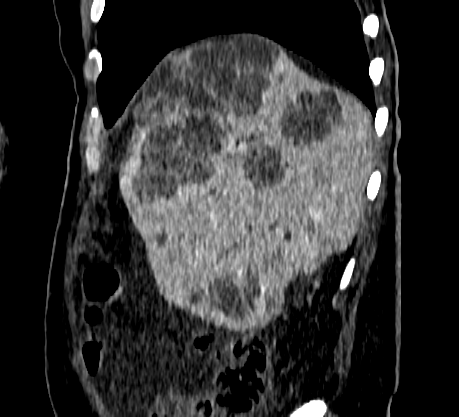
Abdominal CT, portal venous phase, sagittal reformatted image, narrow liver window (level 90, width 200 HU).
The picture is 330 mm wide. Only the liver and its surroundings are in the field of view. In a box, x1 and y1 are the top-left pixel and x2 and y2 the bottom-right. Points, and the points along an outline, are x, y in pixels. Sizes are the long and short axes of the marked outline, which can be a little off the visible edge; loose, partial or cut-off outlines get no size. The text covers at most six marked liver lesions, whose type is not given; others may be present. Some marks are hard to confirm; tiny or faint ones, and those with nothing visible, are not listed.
Description: There are eight marked areas on this plane; they are parts of five liver lesions. (1) Large lobulated hypoattenuating mass lesion, in the right liver lobe, subcapsular, at (230, 72). (2a) Hypoattenuating, poorly enhancing part, 48 x 37 mm, in the right liver lobe, posteriorly, within x1=281 y1=89 x2=342 y2=144. (3a) Hypoattenuating part, 39 x 35 mm, in the right lobe, within x1=207 y1=273 x2=260 y2=319. (2b) 38 x 32 mm hypoattenuating part in the right hepatic lobe, within x1=243 y1=139 x2=288 y2=188. (3b) Hypoattenuating part in the right hepatic lobe, at (272, 302). (3c) Round hypoattenuating, poorly enhancing part, 12 x 11 mm, in the right liver lobe, within x1=190 y1=289 x2=204 y2=302. Lesion 1's attenuation is about 50 HU; the adjacent liver is about 100 HU. It is partially enhancing, ranging from about 25 to 85 HU. It could be a cluster of lesions or two adjacent lesions that have merged.
Conclusion: Multiple liver lesions in the right lobe. All are hypoattenuating to the liver.